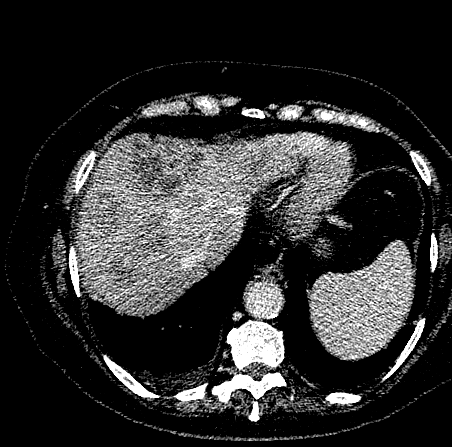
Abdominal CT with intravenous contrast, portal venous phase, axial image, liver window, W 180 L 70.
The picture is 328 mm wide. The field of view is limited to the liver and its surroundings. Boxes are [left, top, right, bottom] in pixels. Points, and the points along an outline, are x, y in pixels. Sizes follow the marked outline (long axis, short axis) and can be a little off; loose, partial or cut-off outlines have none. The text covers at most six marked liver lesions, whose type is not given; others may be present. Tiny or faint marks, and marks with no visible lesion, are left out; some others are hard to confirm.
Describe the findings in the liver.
Four marked liver lesions are seen on this slice. (1) Oval hypoattenuating lesion, 5.7 x 4.3 cm, in the liver, within [126, 137, 203, 197]. (2) Hypoattenuating focal lesion mainly in the right lobe, at (153, 238). (3) Faintly hypoattenuating focal lesion, in the right liver lobe, at (105, 212). (4) Hypoattenuating lesion, 2.0 x 1.8 cm, in the right liver lobe, within [109, 261, 134, 285].
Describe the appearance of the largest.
Lesion 1 measures about 60 HU against about 90 HU in the liver around it.